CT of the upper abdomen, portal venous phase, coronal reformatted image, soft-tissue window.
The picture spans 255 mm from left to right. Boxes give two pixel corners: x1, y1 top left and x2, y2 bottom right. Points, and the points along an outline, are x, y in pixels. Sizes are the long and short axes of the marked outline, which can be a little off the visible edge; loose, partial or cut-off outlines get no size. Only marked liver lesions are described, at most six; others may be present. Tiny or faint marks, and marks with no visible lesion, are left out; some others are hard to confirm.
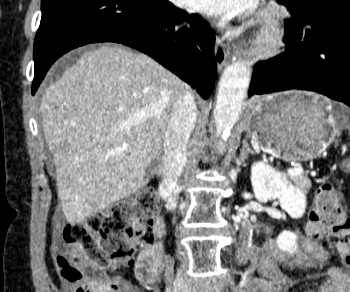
Findings: Hypoattenuating lesion in the right hepatic lobe, about 9 mm. Position: x1=58 y1=141 x2=69 y2=151.
Conclusion: Hypoattenuating lesion, 9 mm, in the right hepatic lobe.